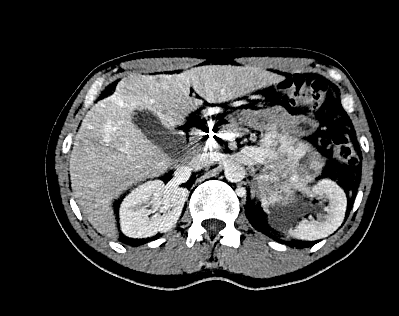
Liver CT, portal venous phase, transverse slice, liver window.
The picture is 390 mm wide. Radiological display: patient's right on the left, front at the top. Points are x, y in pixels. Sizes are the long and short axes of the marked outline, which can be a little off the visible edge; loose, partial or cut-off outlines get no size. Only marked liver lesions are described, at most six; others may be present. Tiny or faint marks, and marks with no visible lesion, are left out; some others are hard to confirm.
FINDINGS: A faintly hypoattenuating lesion is seen in the right liver lobe. It is larger on the slices below. It is hypoattenuating to the liver parenchyma by about 15 HU (70 versus 85 HU). It lies at (91, 138).
IMPRESSION: Faintly hypoattenuating lesion in the right liver lobe on this slice.